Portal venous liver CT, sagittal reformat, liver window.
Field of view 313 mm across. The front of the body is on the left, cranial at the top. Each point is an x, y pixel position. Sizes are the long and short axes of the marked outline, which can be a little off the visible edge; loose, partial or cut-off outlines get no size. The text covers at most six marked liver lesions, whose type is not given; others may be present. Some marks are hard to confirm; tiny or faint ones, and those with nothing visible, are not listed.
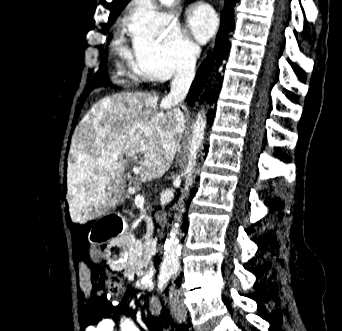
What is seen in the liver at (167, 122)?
Rounded mildly hypoattenuating lesion in the liver, about 17 by 15 mm. It is hypoattenuating to the liver parenchyma by about 15 HU (115 versus 130 HU).
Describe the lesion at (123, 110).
Large lobulated faintly hypoattenuating lesion in the left liver lobe. Its attenuation is about 125 HU; the adjacent liver is about 140 HU. Its outline is notched, as when neighboring lesions touch.